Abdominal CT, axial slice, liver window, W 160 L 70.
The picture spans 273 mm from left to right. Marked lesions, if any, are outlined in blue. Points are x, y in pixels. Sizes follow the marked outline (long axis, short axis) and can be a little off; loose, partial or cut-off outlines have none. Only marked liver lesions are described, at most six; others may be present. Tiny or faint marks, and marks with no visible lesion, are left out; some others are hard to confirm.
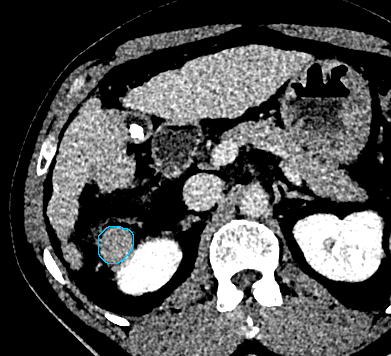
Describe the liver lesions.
This slice shows a mildly hypoattenuating lesion in the right hepatic lobe, posteriorly, about 27 x 23 mm.
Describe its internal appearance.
It is hypoattenuating to the liver parenchyma by about 15 HU (80 versus 95 HU).